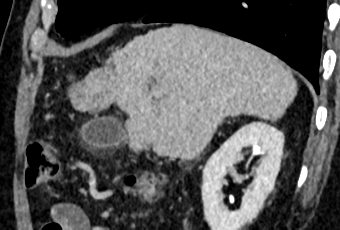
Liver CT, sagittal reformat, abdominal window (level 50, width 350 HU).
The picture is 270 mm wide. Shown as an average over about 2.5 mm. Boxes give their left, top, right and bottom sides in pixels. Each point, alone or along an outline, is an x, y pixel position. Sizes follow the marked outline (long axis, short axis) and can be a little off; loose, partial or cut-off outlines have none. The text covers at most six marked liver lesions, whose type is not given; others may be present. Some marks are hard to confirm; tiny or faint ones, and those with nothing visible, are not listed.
{"findings": "A hypoattenuating lesion is seen in the liver, abutting the liver capsule.", "appearance": "It is hypoattenuating to the liver parenchyma by about 30 HU (75 versus 105 HU).", "position": "(81, 98).", "impression": "Hypoattenuating lesion in the liver."}